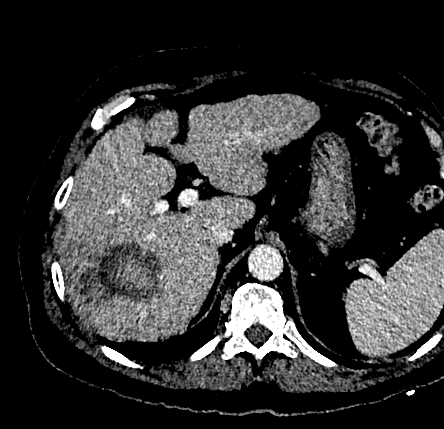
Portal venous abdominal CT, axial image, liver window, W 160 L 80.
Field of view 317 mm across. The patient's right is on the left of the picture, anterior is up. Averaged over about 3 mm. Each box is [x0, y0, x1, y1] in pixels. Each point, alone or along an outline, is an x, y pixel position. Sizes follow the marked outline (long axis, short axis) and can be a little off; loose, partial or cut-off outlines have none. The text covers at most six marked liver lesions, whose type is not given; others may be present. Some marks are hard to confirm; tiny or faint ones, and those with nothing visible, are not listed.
A hypoattenuating lesion is seen in the right hepatic lobe; it measures about 61 x 43 mm on this slice. Its attenuation is about 50 HU; the adjacent liver is about 80 HU. It is partially enhancing, ranging from about 20 to 80 HU. Its bounding box is [80, 243, 161, 301].